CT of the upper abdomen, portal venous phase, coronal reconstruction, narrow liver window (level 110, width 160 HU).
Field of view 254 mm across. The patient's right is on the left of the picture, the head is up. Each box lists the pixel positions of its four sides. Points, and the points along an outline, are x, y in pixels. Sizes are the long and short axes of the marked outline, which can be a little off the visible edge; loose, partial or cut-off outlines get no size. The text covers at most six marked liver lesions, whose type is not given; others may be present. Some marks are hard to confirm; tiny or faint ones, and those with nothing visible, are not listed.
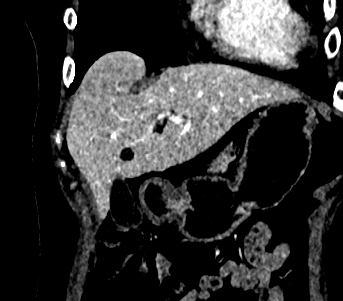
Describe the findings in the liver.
This plane shows a rounded hypoattenuating focal lesion in the liver, about 1.1 x 1.0 cm.
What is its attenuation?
It is well circumscribed.
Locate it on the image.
Its bounding box is left=120, top=147, right=133, bottom=160.